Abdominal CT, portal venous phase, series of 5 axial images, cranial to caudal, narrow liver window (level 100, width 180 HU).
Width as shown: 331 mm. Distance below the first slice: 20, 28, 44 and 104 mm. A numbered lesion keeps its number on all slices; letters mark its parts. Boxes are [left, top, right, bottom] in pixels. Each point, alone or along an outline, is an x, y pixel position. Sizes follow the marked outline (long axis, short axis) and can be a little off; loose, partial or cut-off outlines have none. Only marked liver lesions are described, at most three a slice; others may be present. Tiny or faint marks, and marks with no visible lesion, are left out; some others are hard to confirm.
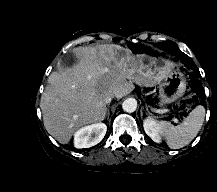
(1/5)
This slice shows two marked areas that join into one lesion outside it. (1a) Large slightly hypoattenuating part, in the left hepatic lobe, at (144, 63). (1b) 29 x 23 mm poorly enhancing, hypoattenuating part mostly in the right hepatic lobe, within [60, 52, 78, 67]. Part 1a is hypoattenuating to the liver parenchyma by about 15 HU (85 versus 100 HU). It may consist of adjoining lesions.
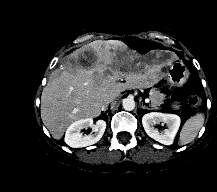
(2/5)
There are four marked areas on this slice; they are parts of two liver lesions. (1a) Lobulated hypoattenuating part in the left lobe, 90 x 41 mm overall, within [109, 47, 167, 73]. (1b) Hypoattenuating part, 57 x 31 mm, in the liver, within [61, 48, 97, 69]. (1c) Hypoattenuating part, 9 mm, in the liver, within [105, 70, 110, 74]. Part 1a measures about 70 HU against about 105 HU in the liver around it. It may consist of adjoining lesions.
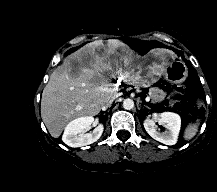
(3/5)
(1) Large hypoattenuating lesion in the liver. It is hypoattenuating to the liver parenchyma by about 25 HU (80 versus 105 HU). It could be a cluster of lesions or two adjacent lesions that have merged. It lies at (121, 58).
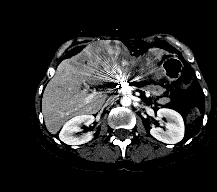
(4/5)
(1) A large lobulated hypoattenuating lesion is seen mainly in the left lobe. It measures about 80 HU against about 105 HU in the liver around it. Its outline is notched, as when neighboring lesions touch. It lies at (114, 52).
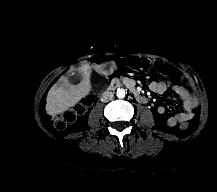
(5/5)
One marked liver lesion appears as two separate parts on this slice. (1a) Lobulated hypoattenuating, poorly enhancing part mainly in the right lobe, at (74, 77). It is larger on the slices above. (1b) Round hypoattenuating part in the liver, at (108, 67). This slice passes near its lower end. Part 1a is hypoattenuating to the liver parenchyma by about 50 HU (50 versus 100 HU). It may consist of adjoining lesions.
Conclusion: Marked liver lesions in both lobes, with areas that join one another between slices.